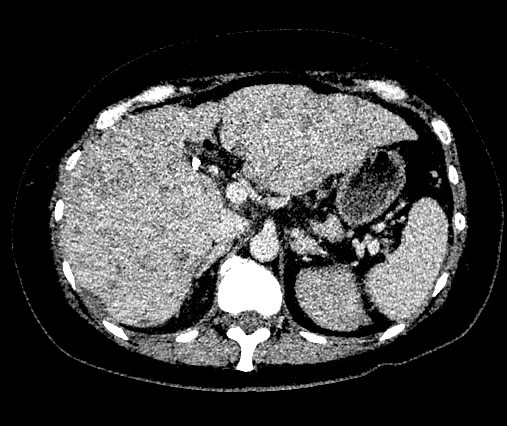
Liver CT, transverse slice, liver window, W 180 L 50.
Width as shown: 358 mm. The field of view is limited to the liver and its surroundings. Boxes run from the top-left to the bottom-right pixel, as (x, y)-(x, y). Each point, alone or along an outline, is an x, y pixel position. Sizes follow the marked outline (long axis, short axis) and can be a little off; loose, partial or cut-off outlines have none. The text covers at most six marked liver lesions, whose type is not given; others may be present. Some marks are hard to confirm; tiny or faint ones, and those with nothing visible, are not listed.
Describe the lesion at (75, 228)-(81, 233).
Hypoattenuating focal lesion in the right liver lobe, about 5 mm. It is too small to characterize.
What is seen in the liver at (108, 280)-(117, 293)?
Oval hypoattenuating lesion in the right lobe, posteriorly, about 10 x 7 mm. It is hypoattenuating to the liver parenchyma by about 35 HU (45 versus 80 HU).
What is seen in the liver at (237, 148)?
Hypoattenuating lesion in the left lobe.